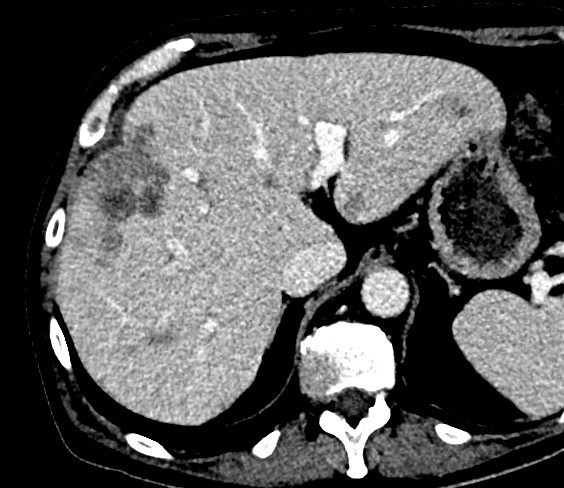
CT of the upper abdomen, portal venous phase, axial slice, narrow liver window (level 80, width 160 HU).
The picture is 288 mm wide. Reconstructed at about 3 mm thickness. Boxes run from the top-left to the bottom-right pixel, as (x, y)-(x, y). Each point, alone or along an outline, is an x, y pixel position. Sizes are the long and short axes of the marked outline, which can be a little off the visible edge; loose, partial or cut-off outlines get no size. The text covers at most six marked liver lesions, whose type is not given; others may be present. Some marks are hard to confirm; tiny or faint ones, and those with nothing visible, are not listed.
Description: At least five marked liver lesions are seen on this slice. (1) Large hypoattenuating mass lesion in the right lobe, at (132, 160). This slice passes near its upper end. (2) Hypoattenuating focal lesion in the liver, at (355, 203). It is larger on the slices above. (3) Ovoid hypoattenuating lesion, 1.4 x 0.8 cm, in the left lobe, within (445, 97)-(469, 117). (4) Hypoattenuating focal lesion in the right hepatic lobe, posteriorly, at (159, 337). This slice passes near its lower end. (5) Hypoattenuating lesion in the liver, at (269, 182). Lesion 1's attenuation is about 70 HU; the adjacent liver is about 105 HU. It may consist of adjoining lesions.
Impression: Multiple liver lesions in both lobes. All are hypoattenuating to the liver.